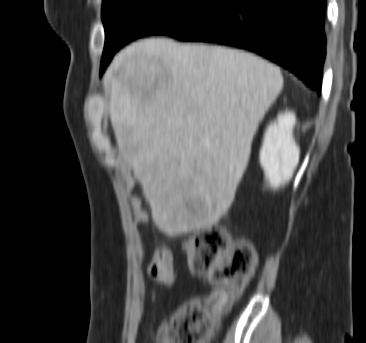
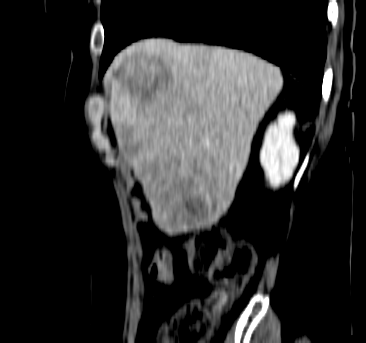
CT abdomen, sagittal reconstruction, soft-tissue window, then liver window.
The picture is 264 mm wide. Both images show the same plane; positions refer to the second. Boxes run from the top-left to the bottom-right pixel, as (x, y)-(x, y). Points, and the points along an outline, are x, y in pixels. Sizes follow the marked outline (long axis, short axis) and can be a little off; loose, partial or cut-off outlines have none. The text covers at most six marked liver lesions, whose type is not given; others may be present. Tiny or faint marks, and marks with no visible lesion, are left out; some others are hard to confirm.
There are three marked areas on this plane; they are parts of two liver lesions. (1a) Large faintly hypoattenuating part in the right lobe, at (173, 190). (2) 41 x 39 mm hypoattenuating mass in the liver, within (115, 49)-(170, 103). (1b) Hypoattenuating part, 25 x 13 mm, mainly in the right lobe, within (120, 128)-(140, 159). Part 1a's attenuation is about 80 HU; the adjacent liver is about 95 HU.